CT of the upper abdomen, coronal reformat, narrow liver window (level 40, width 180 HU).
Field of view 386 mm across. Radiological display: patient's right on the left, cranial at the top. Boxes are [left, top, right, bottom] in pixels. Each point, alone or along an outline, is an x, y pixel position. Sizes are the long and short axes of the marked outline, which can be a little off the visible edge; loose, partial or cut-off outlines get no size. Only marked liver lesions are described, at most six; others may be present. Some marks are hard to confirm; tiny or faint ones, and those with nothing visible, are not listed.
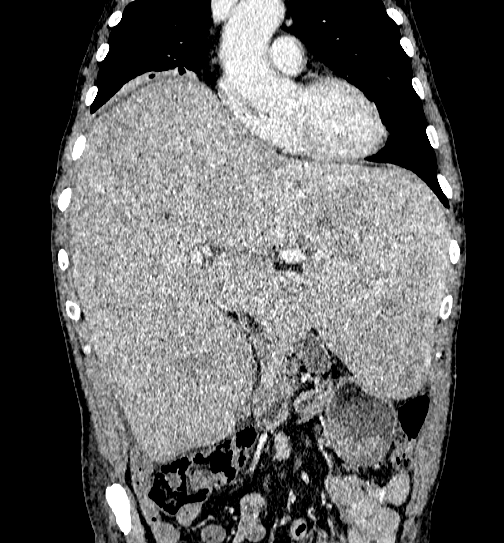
On this image: At least five marked liver lesions are seen on this plane. (1) Large faintly hypoattenuating lesion in the left liver lobe, at (329, 222). (2) Mildly hypoattenuating lesion, in the liver, at (193, 364). This plane passes near its edge. (3) Lesion, in the left liver lobe, at (416, 264). (4) Hypoattenuating focal lesion, in the left liver lobe, at (384, 304). (5) 0.7 cm hypoattenuating lesion in the liver, outline 166,210 168,210 170,214 168,218 164,216 164,212. Lesion 5 is too small to characterize. Lesion 1 is hypoattenuating to the liver parenchyma by about 10 HU (65 versus 75 HU).
Conclusion: Multiple liver lesions.